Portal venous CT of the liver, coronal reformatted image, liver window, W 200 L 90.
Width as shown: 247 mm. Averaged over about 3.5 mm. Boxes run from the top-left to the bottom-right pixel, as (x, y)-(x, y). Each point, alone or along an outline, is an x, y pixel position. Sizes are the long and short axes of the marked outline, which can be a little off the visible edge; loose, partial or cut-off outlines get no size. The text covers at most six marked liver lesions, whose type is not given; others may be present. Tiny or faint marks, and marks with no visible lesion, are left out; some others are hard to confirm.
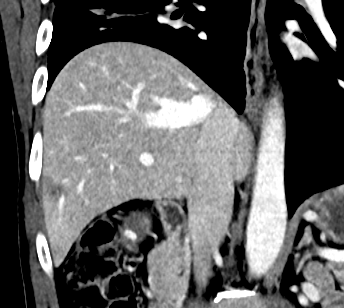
On this image: Hypoattenuating lesion in the right liver lobe. It measures about 80 HU against about 115 HU in the liver around it. Location on the image: (55, 191).
Summary: Hypoattenuating lesion in the right liver lobe.